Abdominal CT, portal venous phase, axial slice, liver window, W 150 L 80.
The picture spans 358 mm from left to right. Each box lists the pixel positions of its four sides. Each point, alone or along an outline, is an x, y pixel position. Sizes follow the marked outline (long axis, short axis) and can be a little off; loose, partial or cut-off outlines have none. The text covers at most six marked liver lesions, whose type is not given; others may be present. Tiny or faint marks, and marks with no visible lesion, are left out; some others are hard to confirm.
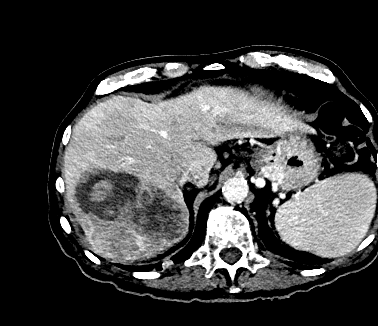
- Findings: Large hypoattenuating, poorly enhancing mass in the right liver lobe.
- Appearance: It measures about 55 HU against about 100 HU in the liver around it.
- Position: (110, 197).
- Impression: Large hypoattenuating, poorly enhancing mass in the right liver lobe on this slice.